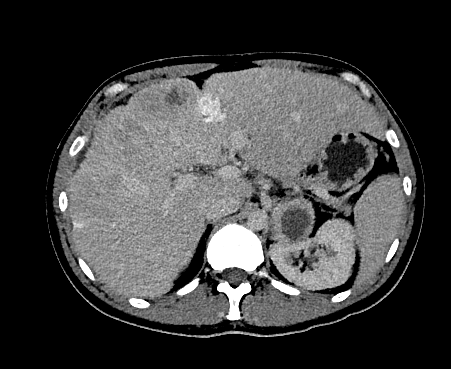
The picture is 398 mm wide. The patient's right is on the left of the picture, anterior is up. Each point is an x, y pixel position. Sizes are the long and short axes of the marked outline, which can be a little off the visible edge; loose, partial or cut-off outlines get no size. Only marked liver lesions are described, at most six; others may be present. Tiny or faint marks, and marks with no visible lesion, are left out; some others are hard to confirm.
CT abdomen, transverse slice, narrow liver window (level 70, width 180 HU).
At least two marked liver lesions are seen on this slice. (1) Slightly hypoattenuating mass, in the liver, at (163, 103). (2) Hyperattenuating lesion in the left liver lobe, at (211, 106). Lesion 1's attenuation is about 70 HU; the adjacent liver is about 85 HU.